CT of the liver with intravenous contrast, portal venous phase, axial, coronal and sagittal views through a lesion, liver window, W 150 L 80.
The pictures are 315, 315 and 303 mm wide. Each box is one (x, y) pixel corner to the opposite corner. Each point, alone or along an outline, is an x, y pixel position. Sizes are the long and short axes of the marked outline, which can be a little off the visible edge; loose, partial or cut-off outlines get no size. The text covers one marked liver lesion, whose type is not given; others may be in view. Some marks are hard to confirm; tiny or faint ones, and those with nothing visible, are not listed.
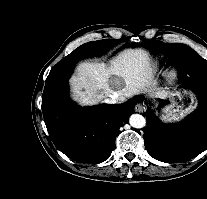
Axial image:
Round hypoattenuating lesion mainly in the left lobe, about 29 x 25 mm. It measures about 85 HU against about 120 HU in the liver around it. Its edge follows 111,75 117,75 118,76 122,77 125,82 125,86 123,88 119,90 113,90 111,89 109,87 108,83 107,82 108,78.
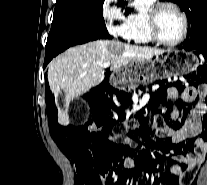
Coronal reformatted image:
28 x 23 mm. Its outline runs through 111,41 118,41 119,42 123,43 124,45 124,52 118,55 113,54 109,52 107,48 107,46 108,45 108,43.
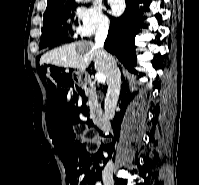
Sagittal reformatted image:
25 x 23 mm. Its edge follows 79,41 86,41 89,43 90,45 90,49 87,53 81,55 80,54 78,54 76,52 75,50 75,46 76,45 76,43.
IMPRESSION: The lesion is 2.9 x 2.4 x 2.4 cm in extent (transverse x anteroposterior x craniocaudal), about 8.4 mL.